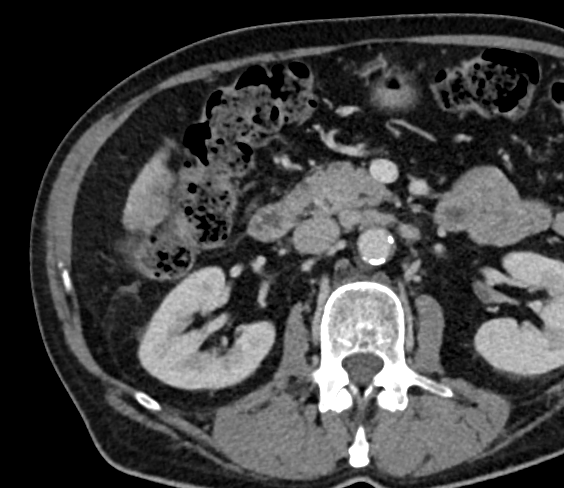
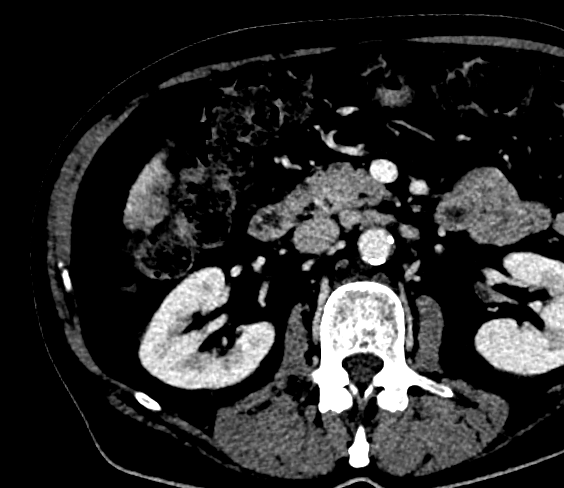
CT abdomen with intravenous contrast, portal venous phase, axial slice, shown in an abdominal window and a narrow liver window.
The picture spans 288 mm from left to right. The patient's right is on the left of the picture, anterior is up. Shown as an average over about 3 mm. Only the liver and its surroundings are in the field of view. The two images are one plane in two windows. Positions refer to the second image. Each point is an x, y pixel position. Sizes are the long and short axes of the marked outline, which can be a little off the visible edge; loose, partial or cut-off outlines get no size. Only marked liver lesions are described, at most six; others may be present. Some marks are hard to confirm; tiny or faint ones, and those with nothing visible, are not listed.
{"findings": "A mass is seen in the right lobe, subcapsular. It is larger on the slices above.", "appearance": "It enhances unevenly, from about 40 to 90 HU.", "position": "(148, 208).", "impression": "Mass in the right lobe."}